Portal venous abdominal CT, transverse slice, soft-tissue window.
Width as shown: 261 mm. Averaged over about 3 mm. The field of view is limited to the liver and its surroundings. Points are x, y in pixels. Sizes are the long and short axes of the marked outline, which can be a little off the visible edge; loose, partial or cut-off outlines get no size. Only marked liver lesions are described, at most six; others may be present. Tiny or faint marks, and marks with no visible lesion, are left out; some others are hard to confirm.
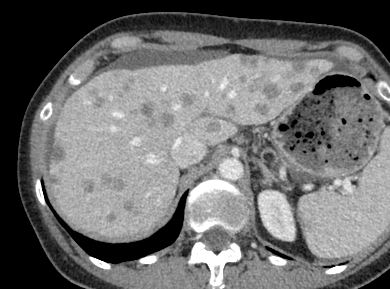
- Findings: This slice shows more than 12 marked liver lesions. (1) Hypoattenuating focal lesion in the liver, at (166, 119). (2) Hypoattenuating focal lesion in the left hepatic lobe, at (270, 90). (3) 15 x 8 mm hypoattenuating focal lesion in the right lobe, at (117, 183). (4) Hypoattenuating lesion, 12 x 8 mm, in the left lobe, at (301, 66). (5) 10 x 9 mm round hypoattenuating lesion in the liver, at (188, 100). (6) 10 x 8 mm round hypoattenuating focal lesion in the left lobe, at (262, 109).
- Appearance: Lesion 1 measures about 75 HU against about 125 HU in the liver around it.
- Impression: Multiple liver lesions in both lobes. All are hypoattenuating to the liver.